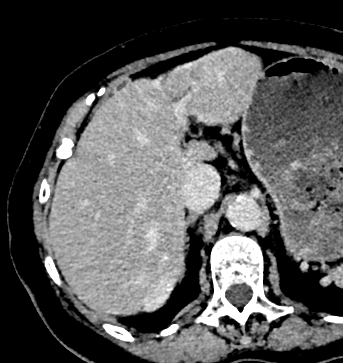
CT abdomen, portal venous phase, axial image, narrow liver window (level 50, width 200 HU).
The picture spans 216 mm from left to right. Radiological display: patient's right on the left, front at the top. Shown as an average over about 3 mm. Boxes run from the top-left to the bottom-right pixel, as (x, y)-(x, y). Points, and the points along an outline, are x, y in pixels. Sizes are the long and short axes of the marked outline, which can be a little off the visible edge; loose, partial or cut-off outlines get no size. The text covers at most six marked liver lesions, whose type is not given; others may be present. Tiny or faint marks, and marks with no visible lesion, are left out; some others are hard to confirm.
FINDINGS: Hyperattenuating lesion in the right liver lobe, toward the back. It is hyperattenuating to the liver parenchyma by about 25 HU (110 versus 85 HU). It lies at (157, 301).
Summary: Hyperattenuating lesion in the right liver lobe on this slice.